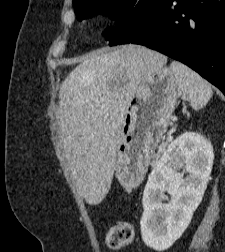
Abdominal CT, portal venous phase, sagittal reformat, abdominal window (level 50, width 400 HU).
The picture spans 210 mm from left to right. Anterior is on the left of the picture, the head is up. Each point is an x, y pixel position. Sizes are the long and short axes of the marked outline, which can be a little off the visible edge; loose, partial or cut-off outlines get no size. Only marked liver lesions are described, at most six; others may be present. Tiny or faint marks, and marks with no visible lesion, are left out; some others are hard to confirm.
{"findings": "This plane shows two marked liver lesions. (1) 27 x 20 mm oval hypoattenuating lesion in the liver, at (118, 83). (2) Hyperattenuating lesion in the liver, at (88, 75).", "appearance": "Lesion 1's attenuation is about 65 HU; the adjacent liver is about 95 HU.", "impression": "Two liver lesions, the largest 2.7 cm on this plane."}